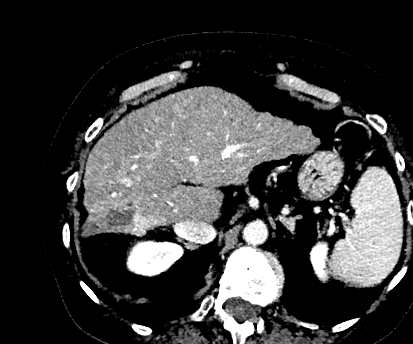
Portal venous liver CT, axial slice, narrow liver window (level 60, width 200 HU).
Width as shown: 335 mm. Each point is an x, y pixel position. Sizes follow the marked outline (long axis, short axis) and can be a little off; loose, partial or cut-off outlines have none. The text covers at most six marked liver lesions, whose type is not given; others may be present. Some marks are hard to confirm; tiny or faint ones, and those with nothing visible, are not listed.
{"findings": "Hypoattenuating, poorly enhancing focal lesion in the right lobe, about 21 x 10 mm.", "appearance": "It measures about 40 HU against about 80 HU in the liver around it.", "impression": "Hypoattenuating, poorly enhancing focal lesion in the right lobe, 2.1 cm on this slice."}